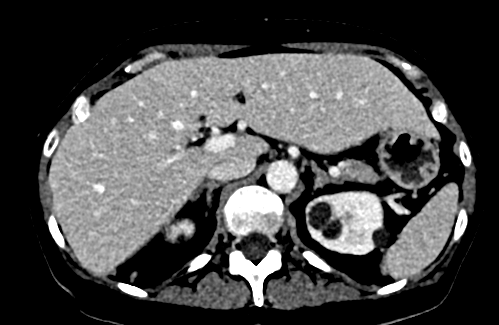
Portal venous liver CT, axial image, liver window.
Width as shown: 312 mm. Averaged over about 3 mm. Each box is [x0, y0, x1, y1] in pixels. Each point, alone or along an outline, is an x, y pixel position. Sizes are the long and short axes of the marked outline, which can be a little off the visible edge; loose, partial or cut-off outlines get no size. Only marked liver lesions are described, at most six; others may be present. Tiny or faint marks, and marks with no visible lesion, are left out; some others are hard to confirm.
On this image: A hypoattenuating lesion is seen in the liver; it measures about 5 mm on this slice. It is too small to characterize. Location on the image: [199, 115, 205, 121].
Summary: Hypoattenuating lesion in the liver, 5 mm on this slice.